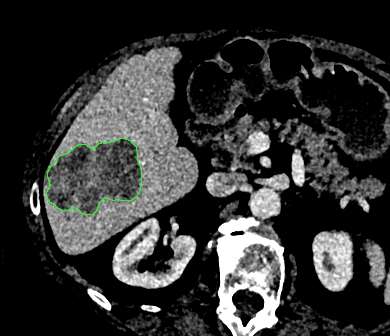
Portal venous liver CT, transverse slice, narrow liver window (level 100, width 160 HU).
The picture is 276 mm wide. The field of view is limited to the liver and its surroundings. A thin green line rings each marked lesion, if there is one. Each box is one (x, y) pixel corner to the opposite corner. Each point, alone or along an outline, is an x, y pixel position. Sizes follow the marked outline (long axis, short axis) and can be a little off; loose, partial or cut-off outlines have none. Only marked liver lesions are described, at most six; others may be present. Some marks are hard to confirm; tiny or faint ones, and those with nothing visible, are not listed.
There is a hypoattenuating lesion in the right hepatic lobe, measuring about 72 by 46 mm. It measures about 70 HU against about 110 HU in the liver around it.